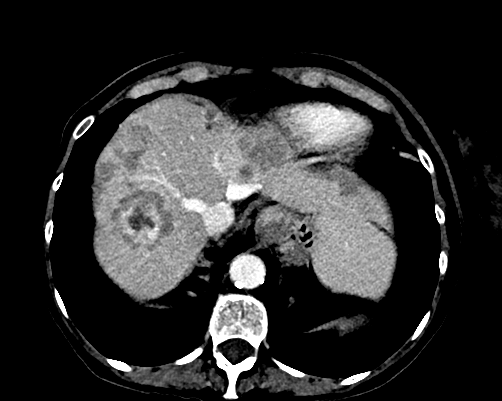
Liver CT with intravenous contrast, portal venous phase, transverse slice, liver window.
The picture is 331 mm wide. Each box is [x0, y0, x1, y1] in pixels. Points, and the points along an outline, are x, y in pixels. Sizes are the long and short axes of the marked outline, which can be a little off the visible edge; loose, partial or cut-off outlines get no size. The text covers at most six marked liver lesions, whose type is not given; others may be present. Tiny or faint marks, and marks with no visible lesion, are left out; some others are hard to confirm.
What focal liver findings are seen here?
This slice shows five marked areas, which belong to three liver lesions. (1a) Hypoattenuating part, 4.2 x 3.8 cm, in the liver, within [112, 190, 174, 248]. (2a) 4.2 x 3.4 cm hypoattenuating part in the left lobe, within [237, 125, 287, 182]. (1b) Hypoattenuating part in the liver, at (125, 154). (3) Hypoattenuating lesion, in the left lobe, at (348, 186). It is larger on the slices below. (2b) Hypoattenuating part in the left lobe, at (216, 123).
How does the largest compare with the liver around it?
Part 1a's attenuation is about 105 HU; the adjacent liver is about 125 HU. It enhances unevenly, from about 55 to 155 HU.